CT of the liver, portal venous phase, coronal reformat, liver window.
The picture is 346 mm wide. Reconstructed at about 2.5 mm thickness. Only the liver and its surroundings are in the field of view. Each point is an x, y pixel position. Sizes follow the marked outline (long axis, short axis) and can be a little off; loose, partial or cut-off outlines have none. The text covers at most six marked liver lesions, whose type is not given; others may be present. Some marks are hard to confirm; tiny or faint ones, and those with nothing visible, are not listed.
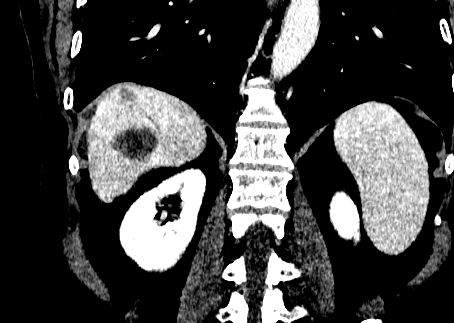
Findings: Two marked liver lesions are seen on this plane. (1) Hypoattenuating, poorly enhancing lesion, 3.1 x 2.5 cm, in the right lobe, at (136, 144). (2) Hypoattenuating focal lesion in the right hepatic lobe, at (125, 94). This plane passes near its edge. Lesion 1 measures about 35 HU against about 120 HU in the liver around it.
IMPRESSION: Multiple liver lesions in the right lobe, up to 3.1 cm here.